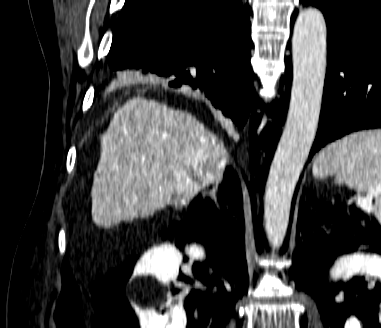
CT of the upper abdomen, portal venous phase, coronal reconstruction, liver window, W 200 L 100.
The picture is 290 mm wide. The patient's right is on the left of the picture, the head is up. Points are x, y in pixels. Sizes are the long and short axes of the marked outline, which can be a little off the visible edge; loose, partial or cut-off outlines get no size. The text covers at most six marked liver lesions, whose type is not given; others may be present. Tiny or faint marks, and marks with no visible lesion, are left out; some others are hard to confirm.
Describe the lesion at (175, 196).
Hypoattenuating focal lesion in the right liver lobe.
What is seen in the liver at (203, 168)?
Hypoattenuating lesion in the right hepatic lobe. Its attenuation is about 115 HU; the adjacent liver is about 135 HU.